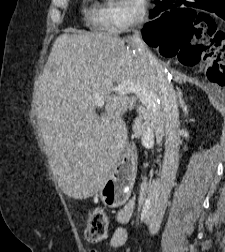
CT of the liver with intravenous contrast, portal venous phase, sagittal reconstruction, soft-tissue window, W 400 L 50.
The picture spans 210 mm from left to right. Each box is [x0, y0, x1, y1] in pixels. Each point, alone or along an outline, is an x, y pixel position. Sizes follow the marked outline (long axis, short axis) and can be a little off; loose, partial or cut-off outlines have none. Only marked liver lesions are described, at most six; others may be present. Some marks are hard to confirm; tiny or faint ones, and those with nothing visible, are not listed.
A hypoattenuating lesion is seen in the liver; it measures about 1.0 x 0.8 cm on this plane. It is hypoattenuating to the liver parenchyma by about 35 HU (60 versus 95 HU). Its outline runs through 50,63 55,63 57,66 53,71 49,71 47,68 48,64.